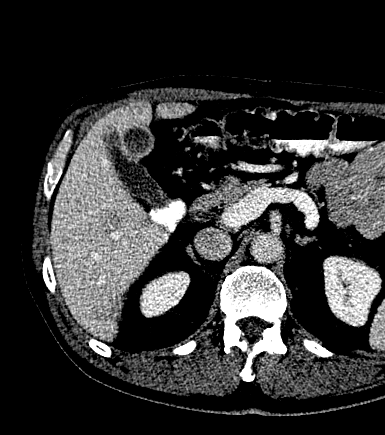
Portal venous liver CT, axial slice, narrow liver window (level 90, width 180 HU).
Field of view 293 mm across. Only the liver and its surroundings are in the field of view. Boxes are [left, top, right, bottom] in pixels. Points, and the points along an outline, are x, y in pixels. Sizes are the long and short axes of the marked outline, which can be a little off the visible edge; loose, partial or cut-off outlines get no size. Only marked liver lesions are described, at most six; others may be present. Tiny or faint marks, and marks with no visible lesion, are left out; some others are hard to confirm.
This slice shows at least two marked liver lesions. (1) 2.2 x 2.1 cm round poorly enhancing, hypoattenuating lesion mostly in the right hepatic lobe, within [123, 128, 150, 154]. (2) Hypoattenuating lesion, in the right hepatic lobe, posteriorly, at (115, 309). It is larger on the slices above. Lesion 1's attenuation is about 35 HU; the adjacent liver is about 110 HU.